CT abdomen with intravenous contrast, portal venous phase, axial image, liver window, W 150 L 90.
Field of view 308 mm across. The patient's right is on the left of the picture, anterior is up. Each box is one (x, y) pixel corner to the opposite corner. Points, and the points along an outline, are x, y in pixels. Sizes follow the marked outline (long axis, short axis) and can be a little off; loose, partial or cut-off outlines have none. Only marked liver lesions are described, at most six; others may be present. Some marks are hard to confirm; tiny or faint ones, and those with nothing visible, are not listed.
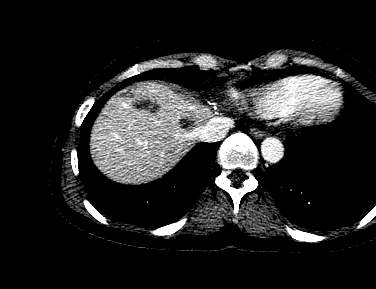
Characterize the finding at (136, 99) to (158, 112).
Oval hypoattenuating, poorly enhancing lesion in the right lobe, toward the front, about 1.9 x 1.0 cm. It measures about 50 HU against about 115 HU in the liver around it. It is well defined.
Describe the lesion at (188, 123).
Hypoattenuating, poorly enhancing lesion in the liver. It is hypoattenuating to the liver parenchyma by about 60 HU (55 versus 115 HU).